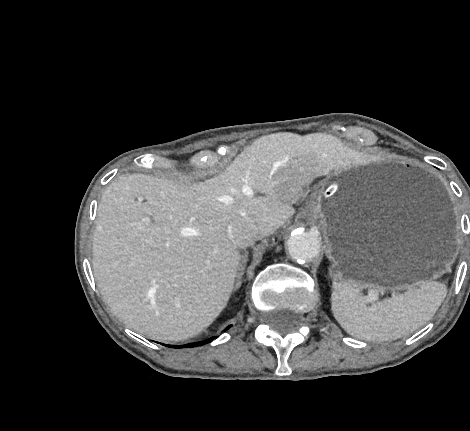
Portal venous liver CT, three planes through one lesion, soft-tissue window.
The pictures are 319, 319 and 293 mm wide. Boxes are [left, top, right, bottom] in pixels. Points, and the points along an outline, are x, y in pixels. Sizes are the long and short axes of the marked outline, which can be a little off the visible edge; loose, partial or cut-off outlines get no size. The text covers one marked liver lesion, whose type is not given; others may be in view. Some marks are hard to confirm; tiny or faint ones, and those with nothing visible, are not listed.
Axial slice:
Oval hypoattenuating mass lesion mostly in the left hepatic lobe, about 3.9 x 2.4 cm. It measures about 90 HU against about 115 HU in the liver around it. Its bounding box is [273, 155, 314, 204].
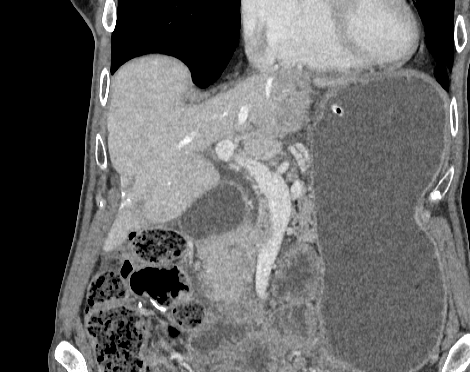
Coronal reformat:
3.9 x 2.6 cm. Its bounding box is [271, 74, 307, 129].
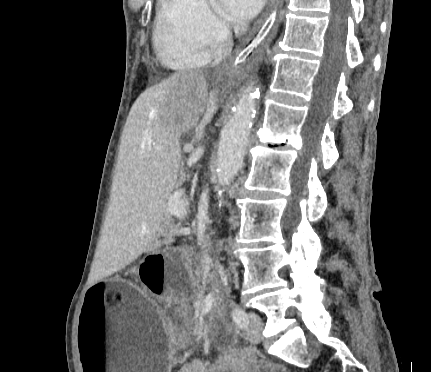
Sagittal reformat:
4.4 x 2.8 cm. Position: [157, 73, 205, 130].
Summary: The lesion has a longest axial diameter of 39 mm over all slices, spans 39 mm from top to bottom and holds about 19 mL.